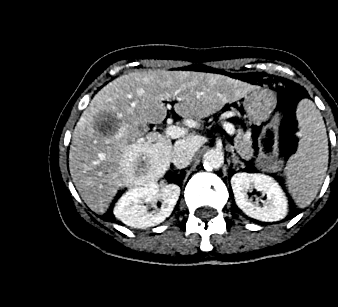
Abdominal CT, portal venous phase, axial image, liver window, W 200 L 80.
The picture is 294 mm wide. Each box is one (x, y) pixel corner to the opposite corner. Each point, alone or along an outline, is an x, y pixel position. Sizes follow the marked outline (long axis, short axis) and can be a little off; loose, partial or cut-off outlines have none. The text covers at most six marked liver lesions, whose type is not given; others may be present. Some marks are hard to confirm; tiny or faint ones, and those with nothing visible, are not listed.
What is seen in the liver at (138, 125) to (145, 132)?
Hypoattenuating focal lesion in the right hepatic lobe, about 0.7 cm.
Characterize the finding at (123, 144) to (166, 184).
Hyperattenuating lesion mainly in the right lobe, about 4.1 x 3.3 cm. Its attenuation is about 130 HU; the adjacent liver is about 105 HU.
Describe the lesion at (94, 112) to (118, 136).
Rounded hypoattenuating, poorly enhancing lesion in the right liver lobe, about 2.3 x 2.1 cm. It is hypoattenuating to the liver parenchyma by about 50 HU (55 versus 105 HU).